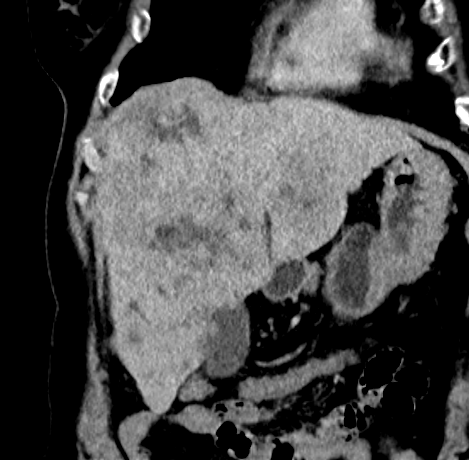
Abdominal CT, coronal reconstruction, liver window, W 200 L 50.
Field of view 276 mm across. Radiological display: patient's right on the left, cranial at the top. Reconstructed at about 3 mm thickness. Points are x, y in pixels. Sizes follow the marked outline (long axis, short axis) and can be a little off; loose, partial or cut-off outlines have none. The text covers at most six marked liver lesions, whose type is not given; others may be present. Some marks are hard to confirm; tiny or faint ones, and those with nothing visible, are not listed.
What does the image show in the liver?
There are at least four marked areas on this plane; they are parts of at least three liver lesions. (1a) Large faintly hypoattenuating part, mostly in the right hepatic lobe, at (212, 233). (2) Faintly hypoattenuating mass in the left lobe, at (307, 198). (1b) Hypoattenuating part in the liver, abutting the liver capsule, at (157, 119). (3) Rounded hypoattenuating lesion, 1.1 x 1.0 cm, in the right lobe, at (133, 337).
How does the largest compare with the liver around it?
Part 1a measures about 60 HU against about 70 HU in the liver around it. It may consist of adjoining lesions.